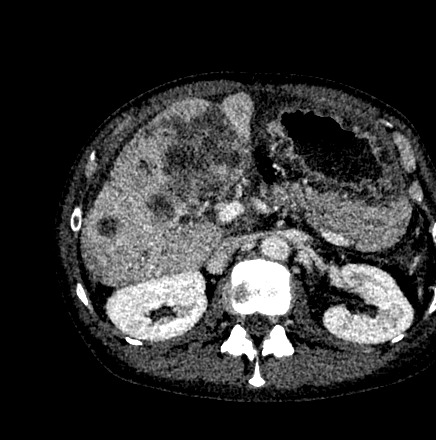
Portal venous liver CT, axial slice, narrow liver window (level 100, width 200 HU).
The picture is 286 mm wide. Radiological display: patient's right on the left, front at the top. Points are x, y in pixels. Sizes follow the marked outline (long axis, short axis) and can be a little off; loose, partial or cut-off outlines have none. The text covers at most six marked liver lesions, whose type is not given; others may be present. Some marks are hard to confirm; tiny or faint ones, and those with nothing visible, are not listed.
FINDINGS: This slice shows at least two marked areas that join into one lesion outside it. (1a) Large lobulated hypoattenuating part in the liver, at (198, 143). (1b) Rounded hypoattenuating, poorly enhancing part, 15 by 13 mm, in the right liver lobe, at (108, 226). Part 1a's attenuation is about 60 HU; the adjacent liver is about 115 HU. It is partially enhancing, ranging from about 30 to 105 HU. It may consist of adjoining lesions.